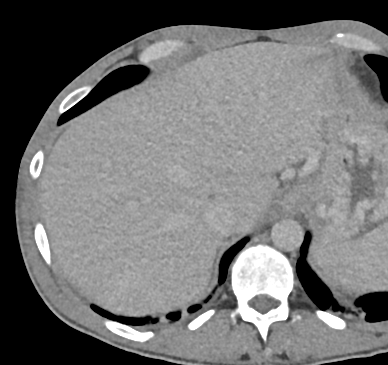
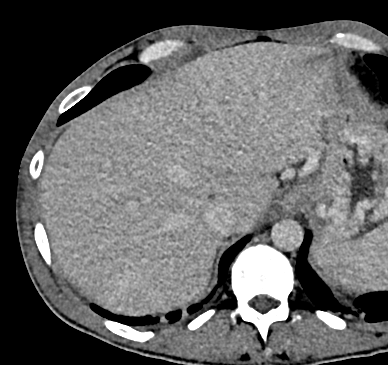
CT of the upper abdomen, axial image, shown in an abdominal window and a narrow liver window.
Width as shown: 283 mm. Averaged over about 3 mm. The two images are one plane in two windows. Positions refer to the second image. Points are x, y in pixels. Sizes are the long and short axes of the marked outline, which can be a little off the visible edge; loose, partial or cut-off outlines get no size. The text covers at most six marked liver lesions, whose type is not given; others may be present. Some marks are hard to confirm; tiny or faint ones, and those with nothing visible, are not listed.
Hypoattenuating lesion in the liver, about 4 mm. At this size it is too small to characterize. Position: (211, 196).